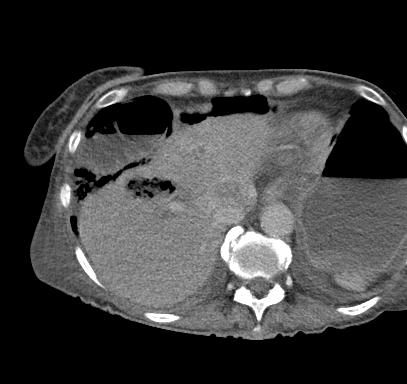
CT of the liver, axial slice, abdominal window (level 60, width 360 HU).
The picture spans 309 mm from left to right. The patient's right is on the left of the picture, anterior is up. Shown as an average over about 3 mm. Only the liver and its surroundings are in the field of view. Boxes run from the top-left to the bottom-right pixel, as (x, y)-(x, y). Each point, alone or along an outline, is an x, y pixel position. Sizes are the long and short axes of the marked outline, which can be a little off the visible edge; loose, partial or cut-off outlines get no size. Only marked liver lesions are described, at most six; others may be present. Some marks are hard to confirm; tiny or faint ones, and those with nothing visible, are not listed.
Findings: A hypoattenuating lesion is seen in the liver. It measures about 60 HU against about 80 HU in the liver around it. Location on the image: (229, 189).
IMPRESSION: Hypoattenuating lesion in the liver.